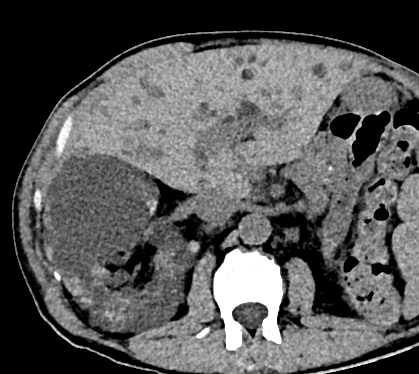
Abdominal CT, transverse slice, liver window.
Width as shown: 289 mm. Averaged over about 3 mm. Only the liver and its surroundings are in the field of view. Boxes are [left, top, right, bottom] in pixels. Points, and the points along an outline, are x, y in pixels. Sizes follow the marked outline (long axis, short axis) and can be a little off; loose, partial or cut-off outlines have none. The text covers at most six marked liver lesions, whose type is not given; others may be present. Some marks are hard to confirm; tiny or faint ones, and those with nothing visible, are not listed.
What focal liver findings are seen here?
This slice shows at least five marked liver lesions. (1) Hypoattenuating lesion, mostly in the left hepatic lobe, at (239, 127). (2) 11 by 10 mm hypoattenuating focal lesion in the left hepatic lobe, within [312, 63, 325, 77]. (3) 9 mm hypoattenuating focal lesion in the left liver lobe, within [241, 69, 253, 80]. (4) Hypoattenuating focal lesion, 10 by 7 mm, in the left lobe, within [198, 103, 208, 116]. (5) Hypoattenuating lesion, 5 mm, in the left lobe, within [248, 55, 255, 62]. Lesions 3 and 5 are too small to characterize.